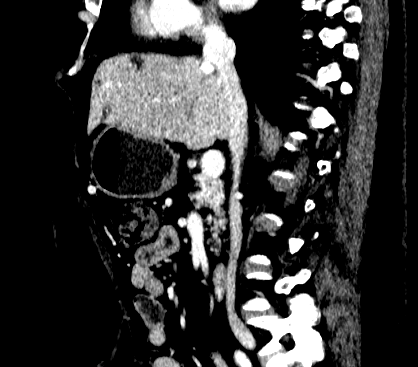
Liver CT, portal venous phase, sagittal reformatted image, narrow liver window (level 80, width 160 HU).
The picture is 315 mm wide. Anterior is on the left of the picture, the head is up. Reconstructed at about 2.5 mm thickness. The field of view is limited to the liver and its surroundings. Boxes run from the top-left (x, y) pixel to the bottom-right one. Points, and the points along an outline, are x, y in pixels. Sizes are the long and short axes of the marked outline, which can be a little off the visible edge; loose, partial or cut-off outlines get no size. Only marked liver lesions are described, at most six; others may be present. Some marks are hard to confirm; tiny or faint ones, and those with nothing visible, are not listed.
Two marked liver lesions are seen on this plane. (1) 11 x 8 mm hypoattenuating focal lesion in the left hepatic lobe, abutting the liver capsule, within (130, 54) to (143, 65). (2) Hypoattenuating lesion, 6 mm, in the left lobe, within (95, 80) to (101, 85). At this size, lesion 2 is too small to characterize. Lesion 1 is hypoattenuating to the liver parenchyma by about 80 HU (25 versus 105 HU).